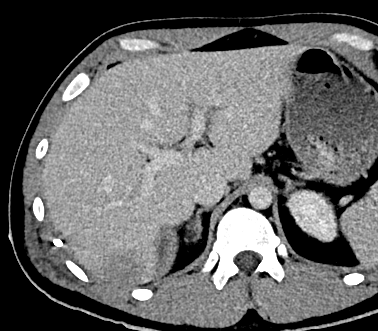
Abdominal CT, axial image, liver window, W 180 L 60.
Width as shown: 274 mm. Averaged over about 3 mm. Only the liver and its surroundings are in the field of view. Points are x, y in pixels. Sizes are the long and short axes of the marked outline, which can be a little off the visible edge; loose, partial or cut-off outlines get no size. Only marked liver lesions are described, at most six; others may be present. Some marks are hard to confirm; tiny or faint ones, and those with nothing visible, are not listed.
There is a hypoattenuating mass lesion in the right lobe, posteriorly, subcapsular, measuring about 30 by 18 mm. It measures about 55 HU against about 85 HU in the liver around it.